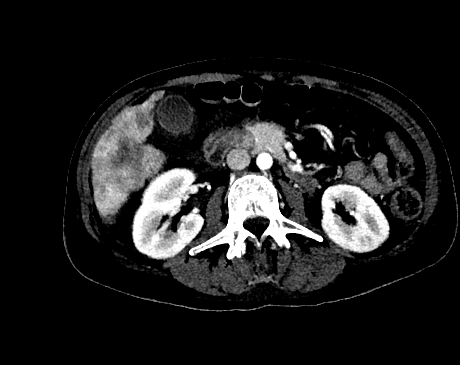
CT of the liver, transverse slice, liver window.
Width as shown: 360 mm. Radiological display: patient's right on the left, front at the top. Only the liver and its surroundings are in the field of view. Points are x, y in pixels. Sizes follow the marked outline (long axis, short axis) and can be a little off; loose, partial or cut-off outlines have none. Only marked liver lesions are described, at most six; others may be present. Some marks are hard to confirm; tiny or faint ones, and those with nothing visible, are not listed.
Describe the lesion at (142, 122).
Hypoattenuating lesion in the right hepatic lobe, toward the front. This slice passes near its lower end. It is hypoattenuating to the liver parenchyma by about 30 HU (65 versus 95 HU).
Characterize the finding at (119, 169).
Hypoattenuating lesion in the right hepatic lobe. It is larger on the slices above. Its attenuation is about 75 HU; the adjacent liver is about 95 HU.